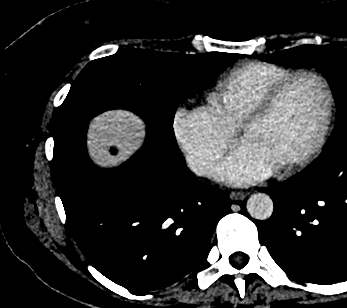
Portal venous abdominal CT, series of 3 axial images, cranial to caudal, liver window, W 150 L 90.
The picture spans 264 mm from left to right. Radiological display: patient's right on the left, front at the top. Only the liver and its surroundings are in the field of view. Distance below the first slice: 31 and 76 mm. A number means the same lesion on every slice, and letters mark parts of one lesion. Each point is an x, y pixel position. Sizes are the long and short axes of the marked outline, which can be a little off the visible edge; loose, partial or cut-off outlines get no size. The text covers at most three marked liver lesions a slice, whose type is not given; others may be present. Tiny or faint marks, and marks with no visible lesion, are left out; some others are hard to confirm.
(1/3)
(1) Hypoattenuating focal lesion in the right liver lobe, about 8 mm. At this size it is too small to characterize. Location on the image: (113, 150).
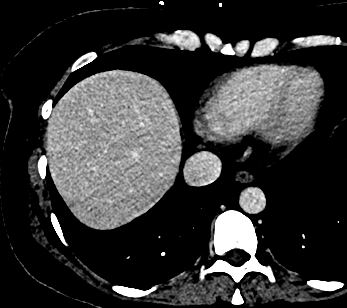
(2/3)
No marked lesion here.
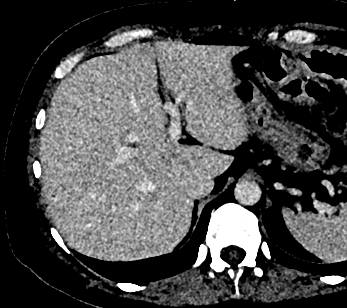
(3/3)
No marked lesion here.
Conclusion: One liver lesion is marked in the scan in the right lobe.